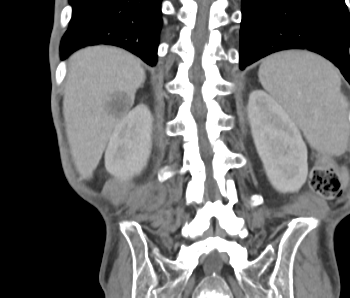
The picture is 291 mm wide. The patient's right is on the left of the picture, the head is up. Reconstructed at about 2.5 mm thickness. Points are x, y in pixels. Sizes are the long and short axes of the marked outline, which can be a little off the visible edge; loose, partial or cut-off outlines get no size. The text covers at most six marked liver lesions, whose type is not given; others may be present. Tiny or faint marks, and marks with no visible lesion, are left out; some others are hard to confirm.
Abdominal CT, coronal reformat, abdominal window (level 40, width 400 HU).
FINDINGS: A round hypoattenuating lesion is seen in the right lobe; it measures about 24 by 22 mm on this plane. It is hypoattenuating to the liver parenchyma by about 50 HU (45 versus 95 HU).
IMPRESSION: Round hypoattenuating lesion in the right lobe, 2.4 cm on this plane.